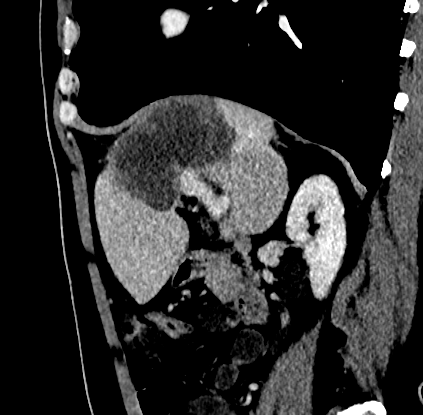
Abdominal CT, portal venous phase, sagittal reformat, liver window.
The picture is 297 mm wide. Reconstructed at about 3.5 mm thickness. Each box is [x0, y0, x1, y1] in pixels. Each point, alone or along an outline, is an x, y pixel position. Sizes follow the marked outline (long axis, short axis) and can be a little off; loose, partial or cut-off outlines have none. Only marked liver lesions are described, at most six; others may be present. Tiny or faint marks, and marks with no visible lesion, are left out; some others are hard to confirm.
This plane shows a poorly enhancing, hypoattenuating mass in the liver, abutting the liver capsule, about 9.0 x 6.3 cm. Its attenuation is about 40 HU; the adjacent liver is about 95 HU. Its bounding box is [114, 94, 234, 210].